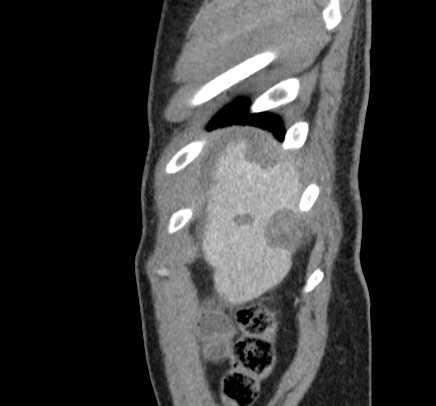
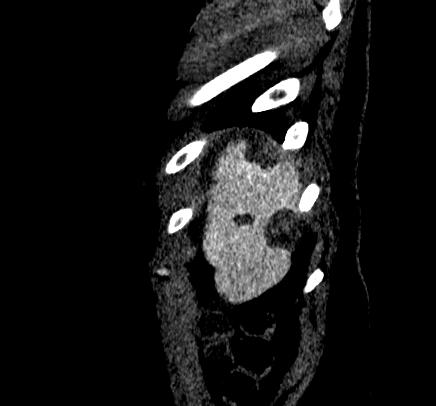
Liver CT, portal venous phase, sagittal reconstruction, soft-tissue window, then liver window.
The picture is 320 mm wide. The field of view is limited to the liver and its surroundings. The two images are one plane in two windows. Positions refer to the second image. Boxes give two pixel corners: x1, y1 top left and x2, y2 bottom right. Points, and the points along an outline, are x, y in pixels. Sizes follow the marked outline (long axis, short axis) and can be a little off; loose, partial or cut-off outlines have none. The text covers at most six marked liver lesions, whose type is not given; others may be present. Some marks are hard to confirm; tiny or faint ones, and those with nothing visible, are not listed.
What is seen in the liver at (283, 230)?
Hypoattenuating, poorly enhancing mass lesion in the right hepatic lobe, posteriorly, about 3.0 x 2.7 cm. Its attenuation is about 50 HU; the adjacent liver is about 110 HU. It is well circumscribed.
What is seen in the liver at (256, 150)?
Hypoattenuating, poorly enhancing mass lesion in the right liver lobe. Only its margin lies in this plane. It is hypoattenuating to the liver parenchyma by about 70 HU (45 versus 115 HU).
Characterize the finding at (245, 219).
Poorly enhancing, hypoattenuating focal lesion in the right liver lobe, about 1.4 x 0.8 cm. It is hypoattenuating to the liver parenchyma by about 60 HU (50 versus 110 HU). Its margin is well defined.